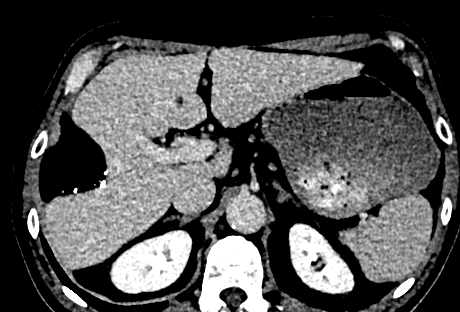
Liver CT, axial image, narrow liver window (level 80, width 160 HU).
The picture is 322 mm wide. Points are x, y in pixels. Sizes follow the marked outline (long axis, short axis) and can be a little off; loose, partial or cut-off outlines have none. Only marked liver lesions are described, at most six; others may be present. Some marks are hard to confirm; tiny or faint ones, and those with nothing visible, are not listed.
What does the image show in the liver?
This slice shows a hypoattenuating lesion in the liver, about 6 mm.
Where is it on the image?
Position: (180, 101).